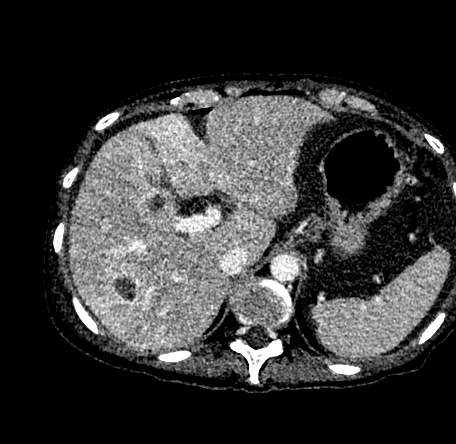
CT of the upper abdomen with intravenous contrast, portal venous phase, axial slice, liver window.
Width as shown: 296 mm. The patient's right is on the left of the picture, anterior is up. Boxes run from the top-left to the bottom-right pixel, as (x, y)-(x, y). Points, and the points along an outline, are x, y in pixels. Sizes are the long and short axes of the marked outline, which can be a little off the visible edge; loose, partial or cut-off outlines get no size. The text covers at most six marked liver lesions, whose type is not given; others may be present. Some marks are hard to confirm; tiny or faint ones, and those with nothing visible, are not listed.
Findings: This slice shows at least two marked liver lesions. (1) Oval poorly enhancing, hypoattenuating focal lesion, 16 x 12 mm, in the right liver lobe, toward the back, within (114, 277)-(134, 299). (2) Hypoattenuating focal lesion, 11 x 10 mm, in the right lobe, within (148, 196)-(163, 212). Lesion 1 is hypoattenuating to the liver parenchyma by about 65 HU (60 versus 125 HU). It is well circumscribed.
Conclusion: Multiple liver lesions in the right lobe, up to 1.6 cm here.